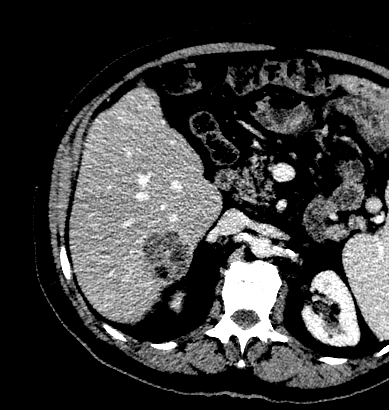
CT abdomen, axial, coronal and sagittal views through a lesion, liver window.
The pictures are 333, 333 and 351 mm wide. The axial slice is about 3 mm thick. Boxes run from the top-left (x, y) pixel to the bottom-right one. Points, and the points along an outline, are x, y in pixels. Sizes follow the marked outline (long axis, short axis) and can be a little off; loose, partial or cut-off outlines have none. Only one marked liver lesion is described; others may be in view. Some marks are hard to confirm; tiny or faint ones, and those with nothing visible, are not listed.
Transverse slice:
This slice shows a round hypoattenuating mass in the right hepatic lobe, about 44 by 40 mm. It measures about 35 HU against about 70 HU in the liver around it. It is heterogeneous, ranging from about -5 to 60 HU. Its bounding box is (143, 232) to (189, 279).
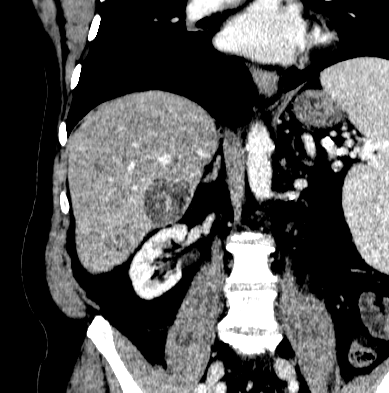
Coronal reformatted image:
45 by 37 mm. Location on the image: (144, 178) to (189, 223).
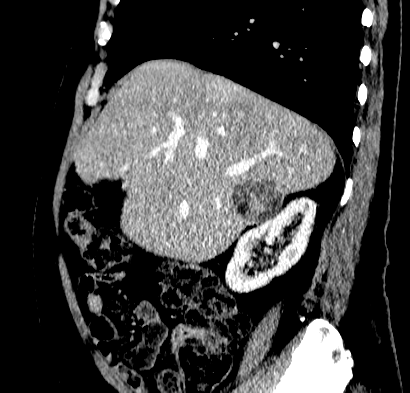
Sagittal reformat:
43 by 39 mm. Its bounding box is (232, 179) to (280, 221).
IMPRESSION: The lesion spans 41 mm transverse, 42 mm anteroposterior and 40 mm craniocaudal, volume about 33 mL.